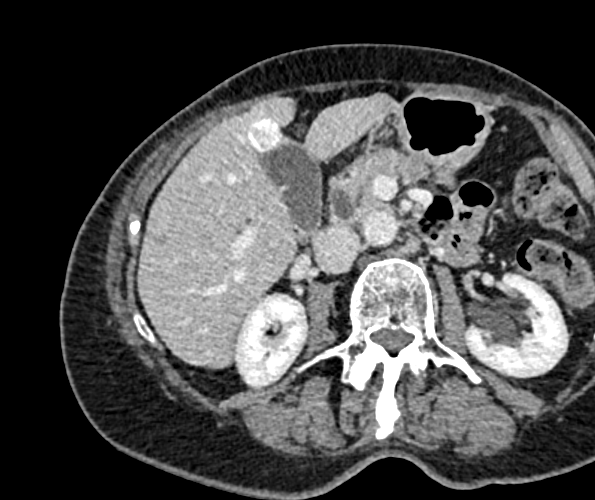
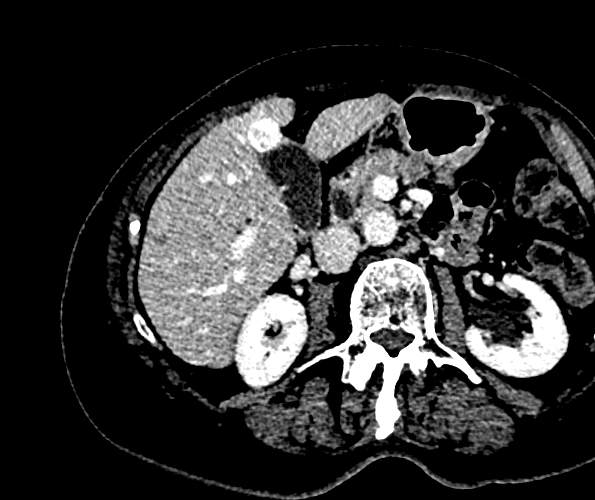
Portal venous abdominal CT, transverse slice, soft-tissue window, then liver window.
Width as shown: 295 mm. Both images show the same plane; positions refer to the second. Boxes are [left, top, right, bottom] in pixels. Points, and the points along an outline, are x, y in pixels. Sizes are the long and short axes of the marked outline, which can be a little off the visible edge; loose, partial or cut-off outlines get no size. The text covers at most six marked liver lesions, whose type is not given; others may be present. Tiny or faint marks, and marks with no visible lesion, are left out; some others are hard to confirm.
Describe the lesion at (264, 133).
Hyperattenuating focal lesion in the liver. Its attenuation is about 195 HU; the adjacent liver is about 130 HU. It contains markedly hyperattenuating material (over 300 HU) at (265, 124).
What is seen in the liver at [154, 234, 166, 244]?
Hypoattenuating lesion in the right liver lobe, about 6 mm. At this size it is too small to characterize.